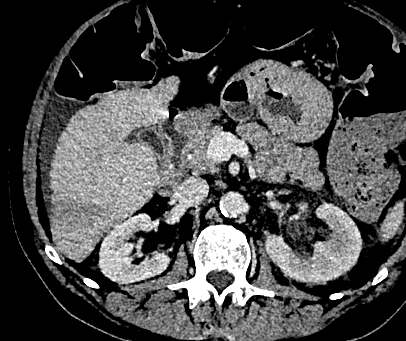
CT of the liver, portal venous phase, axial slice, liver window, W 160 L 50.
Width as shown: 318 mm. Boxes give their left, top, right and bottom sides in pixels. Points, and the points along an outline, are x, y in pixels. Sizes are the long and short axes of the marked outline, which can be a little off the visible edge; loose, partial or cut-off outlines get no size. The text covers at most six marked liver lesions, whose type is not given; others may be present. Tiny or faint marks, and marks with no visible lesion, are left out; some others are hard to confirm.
FINDINGS: This slice shows a slightly hypoattenuating lesion in the right lobe. Its attenuation is about 55 HU; the adjacent liver is about 70 HU. Location on the image: (70, 212).
IMPRESSION: Slightly hypoattenuating lesion in the right lobe.